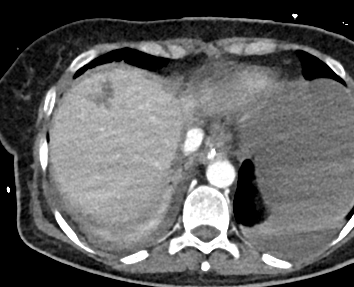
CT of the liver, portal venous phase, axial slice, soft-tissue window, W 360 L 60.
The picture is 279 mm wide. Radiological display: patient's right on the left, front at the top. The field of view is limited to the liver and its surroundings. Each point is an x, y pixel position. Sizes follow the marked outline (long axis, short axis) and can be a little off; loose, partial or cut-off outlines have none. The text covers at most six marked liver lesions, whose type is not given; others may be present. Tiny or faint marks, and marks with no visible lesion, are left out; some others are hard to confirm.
- Findings: A hypoattenuating lesion is seen in the right hepatic lobe, anteriorly; it measures about 2.0 x 1.5 cm on this slice.
- Appearance: Its attenuation is about 60 HU; the adjacent liver is about 125 HU.
- Impression: Hypoattenuating lesion in the right hepatic lobe, up to 2.0 cm here.